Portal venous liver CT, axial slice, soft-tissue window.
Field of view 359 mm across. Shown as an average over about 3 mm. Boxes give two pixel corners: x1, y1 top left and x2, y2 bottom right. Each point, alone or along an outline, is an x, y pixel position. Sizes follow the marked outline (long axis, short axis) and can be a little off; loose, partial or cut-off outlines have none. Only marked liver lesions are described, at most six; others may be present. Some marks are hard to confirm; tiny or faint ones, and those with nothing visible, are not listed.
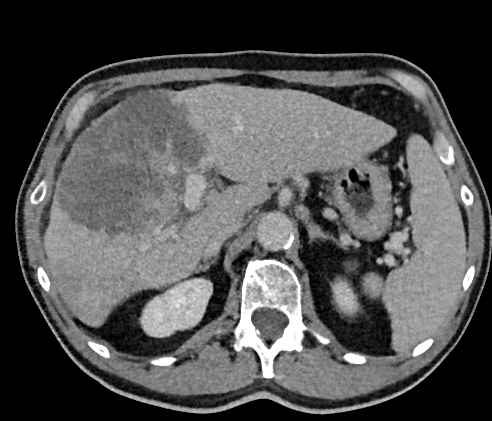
{"findings": "This slice shows a poorly enhancing, hypoattenuating mass lesion mostly in the right hepatic lobe, abutting the liver capsule, about 11.7 x 8.6 cm.", "appearance": "It measures about 35 HU against about 90 HU in the liver around it.", "position": "Its outline runs through 146,92 164,93 184,106 204,153 192,167 169,159 163,162 168,187 157,205 165,212 161,220 148,220 134,234 114,235 74,222 57,196 76,142 99,120 127,109.", "impression": "Poorly enhancing, hypoattenuating mass lesion mostly in the right hepatic lobe, 11.7 cm on this slice."}